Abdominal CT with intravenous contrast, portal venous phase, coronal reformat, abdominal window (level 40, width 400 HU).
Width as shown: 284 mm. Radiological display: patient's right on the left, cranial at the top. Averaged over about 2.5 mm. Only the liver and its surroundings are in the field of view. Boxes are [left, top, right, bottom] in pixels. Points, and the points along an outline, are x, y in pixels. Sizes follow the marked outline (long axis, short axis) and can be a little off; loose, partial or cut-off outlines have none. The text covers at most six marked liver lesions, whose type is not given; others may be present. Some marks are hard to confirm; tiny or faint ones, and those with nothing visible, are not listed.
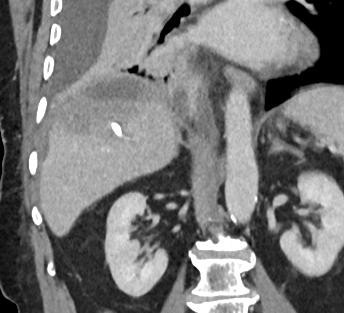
On this image: Large hypoattenuating mass in the right liver lobe. It is hypoattenuating to the liver parenchyma by about 35 HU (65 versus 100 HU). It is heterogeneous, ranging from about 25 to 90 HU. It contains markedly hyperattenuating material (over 500 HU) at (112, 123). Position: (92, 109).
IMPRESSION: Large hypoattenuating mass in the right liver lobe.